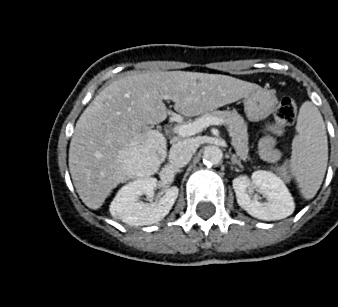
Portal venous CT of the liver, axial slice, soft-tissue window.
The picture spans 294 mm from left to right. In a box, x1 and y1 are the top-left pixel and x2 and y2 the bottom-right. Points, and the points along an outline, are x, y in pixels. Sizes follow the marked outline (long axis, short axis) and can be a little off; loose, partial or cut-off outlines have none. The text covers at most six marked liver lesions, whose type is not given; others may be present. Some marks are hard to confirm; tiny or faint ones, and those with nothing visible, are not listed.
Three marked liver lesions are seen on this slice. (1) Hyperattenuating lesion, mostly in the right hepatic lobe, at (144, 155). (2) Hypoattenuating focal lesion in the right hepatic lobe, at (142, 129). It is larger on the slices above. (3) Hypoattenuating lesion, 4 mm, in the left lobe, within x1=196 y1=79 x2=199 y2=82. Lesion 3 is too small to characterize. Lesion 1's attenuation is about 135 HU; the adjacent liver is about 105 HU.